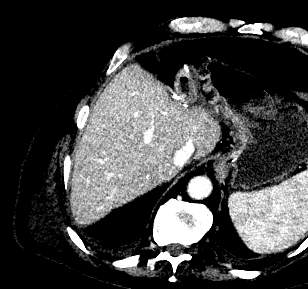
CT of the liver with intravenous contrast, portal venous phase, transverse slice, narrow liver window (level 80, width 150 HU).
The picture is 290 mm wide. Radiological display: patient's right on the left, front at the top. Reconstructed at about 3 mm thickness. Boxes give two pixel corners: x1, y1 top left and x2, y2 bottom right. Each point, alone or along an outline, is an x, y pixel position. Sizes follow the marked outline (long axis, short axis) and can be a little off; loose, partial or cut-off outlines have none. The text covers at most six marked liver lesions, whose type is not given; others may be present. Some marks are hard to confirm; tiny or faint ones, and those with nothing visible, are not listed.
On this image: No liver lesion is outlined on this slice. The liver measures about 110 HU.